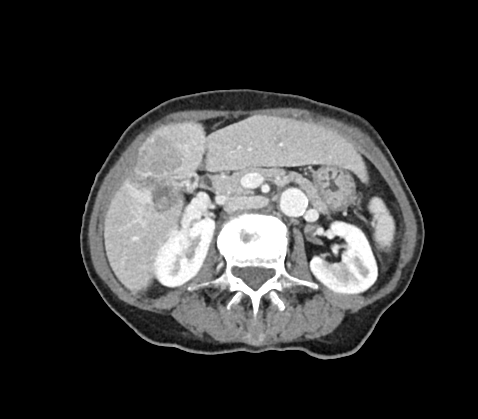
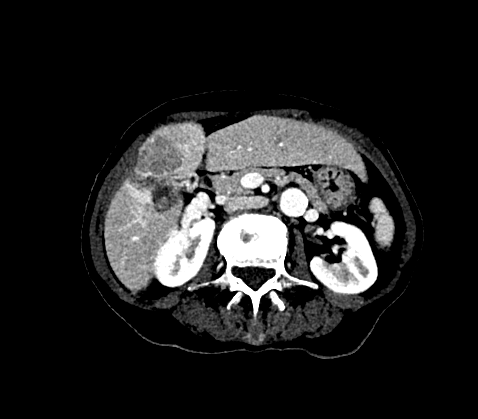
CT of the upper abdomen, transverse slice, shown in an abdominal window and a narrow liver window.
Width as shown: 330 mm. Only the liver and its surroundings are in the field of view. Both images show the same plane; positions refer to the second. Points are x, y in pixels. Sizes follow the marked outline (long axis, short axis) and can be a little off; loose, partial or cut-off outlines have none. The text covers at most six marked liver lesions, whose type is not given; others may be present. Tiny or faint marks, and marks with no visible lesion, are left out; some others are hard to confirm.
There is a hypoattenuating lesion mainly in the right lobe. Its attenuation is about 110 HU; the adjacent liver is about 145 HU. Its attenuation is heterogeneous, from about 60 to 140 HU. It lies at (162, 160).